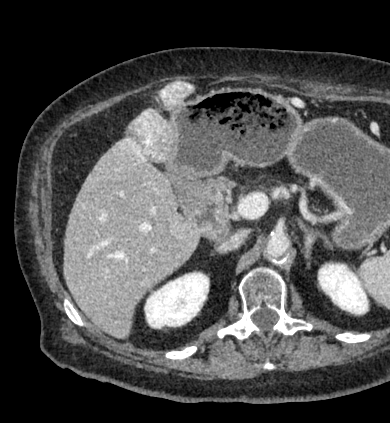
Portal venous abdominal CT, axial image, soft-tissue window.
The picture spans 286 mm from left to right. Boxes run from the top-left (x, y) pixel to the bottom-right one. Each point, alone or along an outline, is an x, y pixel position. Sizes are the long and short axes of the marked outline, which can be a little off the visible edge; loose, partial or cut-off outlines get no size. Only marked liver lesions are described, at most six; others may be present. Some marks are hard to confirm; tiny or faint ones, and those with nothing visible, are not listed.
On this image: A lesion is seen in the right lobe, toward the front. It is larger on the slices above. Location on the image: (133, 133).
Impression: Lesion in the right lobe.